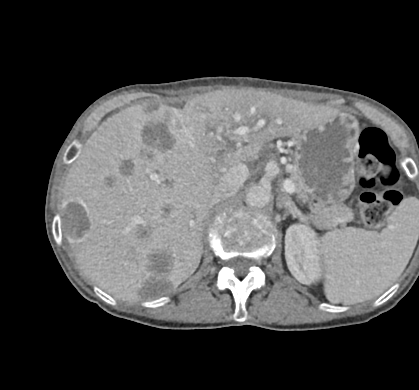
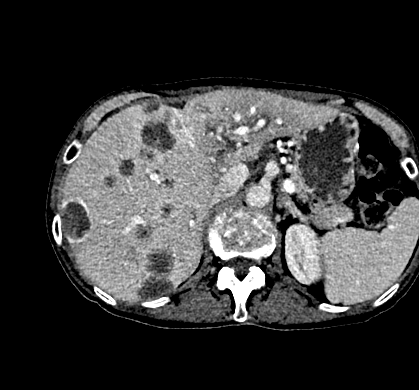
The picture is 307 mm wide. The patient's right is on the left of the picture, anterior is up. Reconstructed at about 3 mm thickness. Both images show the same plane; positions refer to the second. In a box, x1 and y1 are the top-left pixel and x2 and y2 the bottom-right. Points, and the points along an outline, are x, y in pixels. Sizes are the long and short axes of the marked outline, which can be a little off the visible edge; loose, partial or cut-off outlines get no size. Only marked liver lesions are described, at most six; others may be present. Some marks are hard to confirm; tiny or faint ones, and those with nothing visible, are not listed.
Portal venous abdominal CT, transverse slice, shown in an abdominal window and a narrow liver window.
Description: There are eight marked areas on this slice; they are parts of five liver lesions. (1a) Lobulated poorly enhancing, hypoattenuating part in the right liver lobe, posteriorly, at (159, 263). This slice passes near its lower end. (2a) Lobulated hypoattenuating, poorly enhancing part, 36 x 26 mm overall, in the liver, within x1=141 y1=113 x2=174 y2=158. (1b) Hypoattenuating part in the right lobe, at (76, 214). It is larger on the slices above. (3) 13 x 11 mm hypoattenuating, poorly enhancing focal lesion in the right hepatic lobe, within x1=119 y1=159 x2=134 y2=175. (1c) Hypoattenuating, poorly enhancing part, in the right hepatic lobe, at (143, 232). This slice passes near its lower end. (2b) Poorly enhancing, hypoattenuating part, 11 x 8 mm, in the liver, within x1=144 y1=103 x2=158 y2=113. Part 1a measures about 45 HU against about 100 HU in the liver around it. Its outline is notched, as when neighboring lesions touch.
Summary: Multiple liver lesions. All are hypoattenuating to the liver.